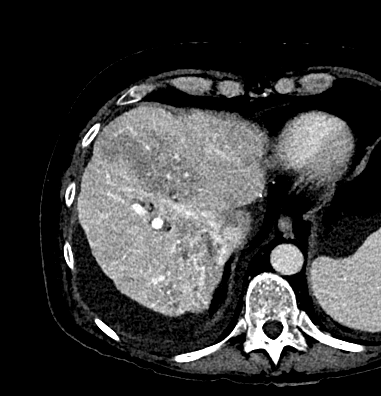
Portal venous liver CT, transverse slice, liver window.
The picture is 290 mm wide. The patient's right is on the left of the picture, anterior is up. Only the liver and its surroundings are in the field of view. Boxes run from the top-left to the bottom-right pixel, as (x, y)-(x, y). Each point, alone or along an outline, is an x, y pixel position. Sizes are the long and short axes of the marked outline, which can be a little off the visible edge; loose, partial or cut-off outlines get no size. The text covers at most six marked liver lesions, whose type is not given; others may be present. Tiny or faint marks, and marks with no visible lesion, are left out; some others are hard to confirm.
Two focal liver lesions are marked on this slice. (1) Large hypoattenuating mass, mainly in the right lobe, at (147, 159). (2) Slightly hypoattenuating mass, mainly in the right lobe, at (202, 250). Lesion 1's attenuation is about 105 HU; the adjacent liver is about 125 HU.